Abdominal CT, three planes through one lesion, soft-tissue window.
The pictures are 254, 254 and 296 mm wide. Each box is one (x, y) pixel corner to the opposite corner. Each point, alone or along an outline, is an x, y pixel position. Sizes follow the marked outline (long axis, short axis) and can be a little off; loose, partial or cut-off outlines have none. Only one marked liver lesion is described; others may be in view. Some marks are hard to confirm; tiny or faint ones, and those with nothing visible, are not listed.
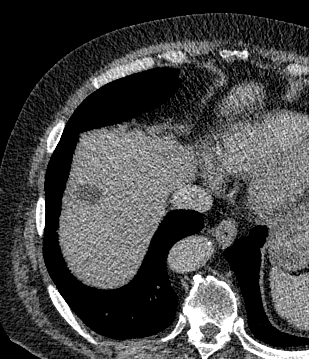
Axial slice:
This slice shows an oval hypoattenuating lesion in the right hepatic lobe, about 2.3 x 1.7 cm. It measures about 10 HU against about 65 HU in the liver around it. Its bounding box is (75, 184) to (102, 204).
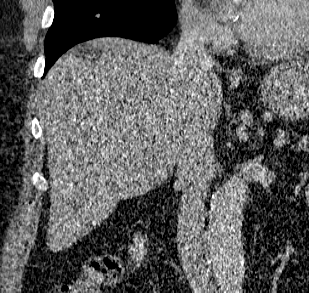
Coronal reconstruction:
2.3 x 1.6 cm. Position: (75, 44) to (102, 62).
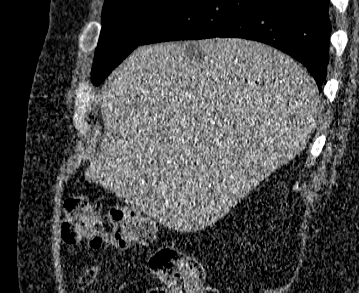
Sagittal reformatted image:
1.8 x 1.4 cm. It lies within (185, 43) to (204, 62).
Impression: The lesion is 2.3 x 1.7 x 1.7 cm in extent (transverse x anteroposterior x craniocaudal), about 3 mL.